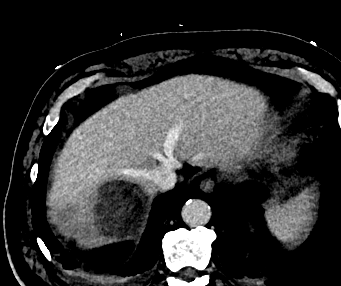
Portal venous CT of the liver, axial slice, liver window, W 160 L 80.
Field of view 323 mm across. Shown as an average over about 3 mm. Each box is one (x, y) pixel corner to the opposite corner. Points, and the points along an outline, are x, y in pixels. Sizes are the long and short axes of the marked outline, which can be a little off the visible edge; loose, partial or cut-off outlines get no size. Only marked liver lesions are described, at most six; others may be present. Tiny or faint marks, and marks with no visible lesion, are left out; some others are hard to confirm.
Description: Hypoattenuating lesion mainly in the right lobe, subcapsular, about 63 by 57 mm. Its attenuation is about 25 HU; the adjacent liver is about 85 HU. Its outline runs through 111,179 129,180 135,182 139,184 149,196 149,208 145,223 140,233 135,237 120,240 114,240 108,239 103,236 98,236 97,230 94,226 91,218 93,199 96,195 98,187 102,183.
Impression: Hypoattenuating lesion mainly in the right lobe, 6.3 cm on this slice.